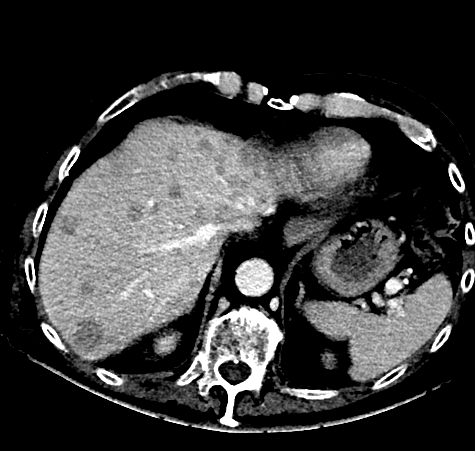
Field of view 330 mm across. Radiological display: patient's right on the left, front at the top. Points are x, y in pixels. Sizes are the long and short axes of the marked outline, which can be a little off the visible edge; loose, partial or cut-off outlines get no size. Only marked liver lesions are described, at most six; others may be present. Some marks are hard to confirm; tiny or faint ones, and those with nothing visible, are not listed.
CT of the upper abdomen with intravenous contrast, portal venous phase, axial image, liver window, W 150 L 80.
Findings: This slice shows at least eight marked areas, which belong to at least six liver lesions. (1) 2.4 x 2.0 cm hypoattenuating lesion in the right hepatic lobe, toward the back, at (88, 333). (2a) Hypoattenuating part in the left lobe, at (249, 156). (2b) Mildly hypoattenuating part in the left hepatic lobe, at (205, 147). (3) 1.5 x 1.4 cm round faintly hypoattenuating lesion in the right hepatic lobe, at (68, 225). (4) Hypoattenuating lesion in the right liver lobe, at (135, 212). It is larger on the slices below. (5) Round hypoattenuating lesion, 1.0 x 1.0 cm, in the liver, at (175, 191). Lesion 1's attenuation is about 75 HU; the adjacent liver is about 100 HU.
Summary: Multiple liver lesions in both lobes. All are hypoattenuating to the liver.